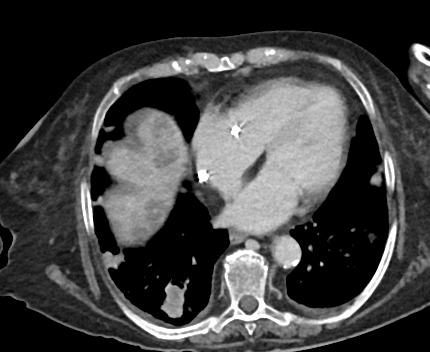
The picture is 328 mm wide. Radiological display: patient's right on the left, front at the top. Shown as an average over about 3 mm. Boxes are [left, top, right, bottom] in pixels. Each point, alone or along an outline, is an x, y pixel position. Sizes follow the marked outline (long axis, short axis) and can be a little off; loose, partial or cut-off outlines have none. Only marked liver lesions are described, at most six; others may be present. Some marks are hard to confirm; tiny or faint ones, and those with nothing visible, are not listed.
Liver CT with intravenous contrast, portal venous phase, transverse slice, soft-tissue window, W 400 L 50.
Description: This slice shows two marked areas that join into one lesion outside it. (1a) Lobulated hypoattenuating part, in the liver, at (163, 156). This slice passes near its upper end. (1b) Hypoattenuating, poorly enhancing part in the right lobe, at (155, 210). This slice passes near its upper end. Part 1a is hypoattenuating to the liver parenchyma by about 30 HU (65 versus 95 HU). It could be a cluster of lesions or two adjacent lesions that have merged.